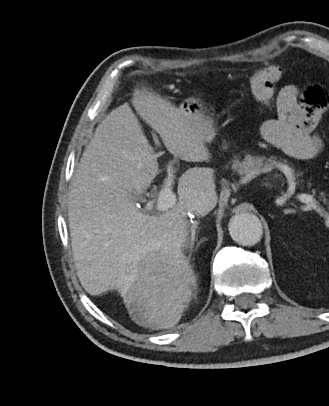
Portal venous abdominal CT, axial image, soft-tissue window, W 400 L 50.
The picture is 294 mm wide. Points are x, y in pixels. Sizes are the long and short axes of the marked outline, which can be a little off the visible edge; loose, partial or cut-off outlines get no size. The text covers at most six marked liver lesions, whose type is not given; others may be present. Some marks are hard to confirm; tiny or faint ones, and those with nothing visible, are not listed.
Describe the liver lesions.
A hypoattenuating mass lesion is seen in the right liver lobe, abutting the liver capsule; it measures about 70 x 56 mm on this slice.
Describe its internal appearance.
It is hypoattenuating to the liver parenchyma by about 25 HU (75 versus 100 HU).